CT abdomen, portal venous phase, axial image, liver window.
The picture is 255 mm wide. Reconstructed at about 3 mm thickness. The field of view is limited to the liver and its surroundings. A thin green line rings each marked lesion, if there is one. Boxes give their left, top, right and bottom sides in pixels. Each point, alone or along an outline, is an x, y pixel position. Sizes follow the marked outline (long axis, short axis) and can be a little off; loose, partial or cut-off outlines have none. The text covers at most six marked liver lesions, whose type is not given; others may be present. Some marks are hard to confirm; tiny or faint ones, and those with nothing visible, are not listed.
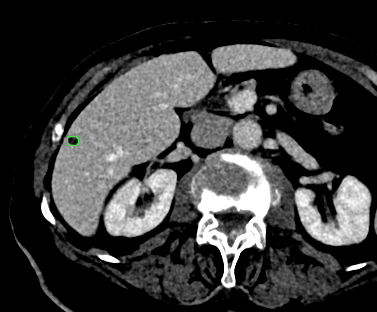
A hypoattenuating lesion is seen in the right liver lobe; it measures about 0.7 cm on this slice. At this size it is too small to characterize.